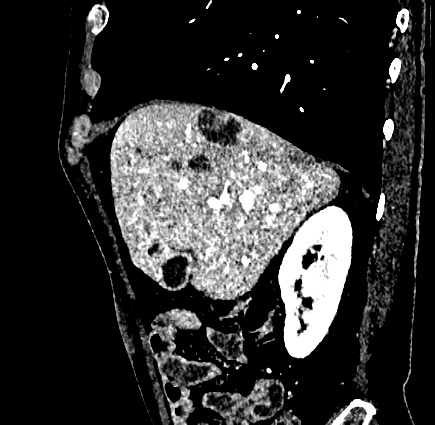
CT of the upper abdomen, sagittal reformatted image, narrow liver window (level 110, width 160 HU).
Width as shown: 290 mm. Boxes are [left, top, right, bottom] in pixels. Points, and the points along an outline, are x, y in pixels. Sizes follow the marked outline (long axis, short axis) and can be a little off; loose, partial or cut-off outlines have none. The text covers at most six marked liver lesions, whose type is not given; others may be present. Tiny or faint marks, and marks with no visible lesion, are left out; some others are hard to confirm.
Findings: At least four marked liver lesions are seen on this plane. (1) Ovoid hypoattenuating lesion, 31 by 23 mm, mainly in the right lobe, subcapsular, outline 209,108 226,111 235,117 239,125 239,130 234,143 231,143 230,145 220,145 219,143 211,142 206,139 201,133 198,125 198,117 201,111 208,110. (2) Round hypoattenuating lesion, 14 by 12 mm, in the liver, outline 199,155 204,156 209,165 208,169 203,170 202,172 197,172 189,167 189,162 191,159. (3) Hypoattenuating lesion, in the liver, at (154, 250). This plane passes near its edge. (4) 5 mm hypoattenuating lesion in the liver, within [173, 162, 179, 169]. At this size, lesion 4 is too small to characterize. Lesion 1 is hypoattenuating to the liver parenchyma by about 75 HU (55 versus 130 HU). Its attenuation is heterogeneous. It is well circumscribed.
Impression: Multiple liver lesions, up to 3.1 cm here. All are hypoattenuating to the liver.